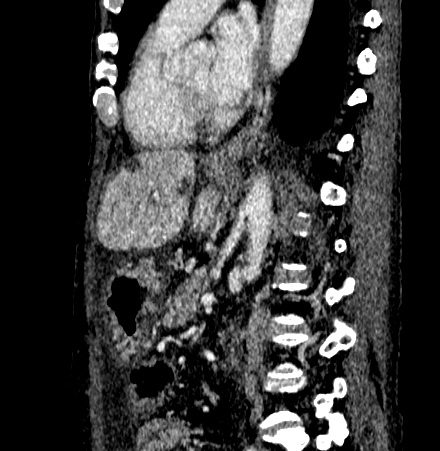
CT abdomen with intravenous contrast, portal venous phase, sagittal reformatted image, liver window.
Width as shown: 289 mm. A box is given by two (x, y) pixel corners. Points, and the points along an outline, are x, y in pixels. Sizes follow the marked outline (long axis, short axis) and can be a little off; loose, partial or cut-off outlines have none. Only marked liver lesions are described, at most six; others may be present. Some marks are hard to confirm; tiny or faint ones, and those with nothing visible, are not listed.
Description: Two focal liver lesions are marked on this plane. (1) Rounded hypoattenuating, poorly enhancing lesion in the left liver lobe, at (134, 163). Only its margin lies in this plane. (2) 11 by 8 mm hypoattenuating, poorly enhancing lesion in the left lobe, within (178, 180)-(189, 196). Lesion 1's attenuation is about 45 HU; the adjacent liver is about 110 HU. It is well circumscribed.
Impression: Multiple liver lesions in the left lobe.